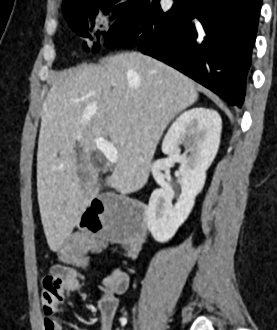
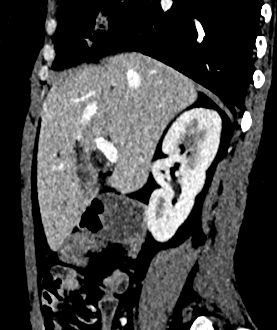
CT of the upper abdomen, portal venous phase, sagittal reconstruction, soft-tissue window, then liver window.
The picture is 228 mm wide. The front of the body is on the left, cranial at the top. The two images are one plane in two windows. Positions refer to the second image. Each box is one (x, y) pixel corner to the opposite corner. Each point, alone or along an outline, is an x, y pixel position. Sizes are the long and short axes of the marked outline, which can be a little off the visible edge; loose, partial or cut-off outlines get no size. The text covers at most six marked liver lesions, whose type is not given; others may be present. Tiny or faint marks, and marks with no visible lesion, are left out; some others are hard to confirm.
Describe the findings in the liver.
There is a hypoattenuating lesion in the liver.
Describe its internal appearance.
It measures about 60 HU against about 95 HU in the liver around it. It is partially enhancing, ranging from about 25 to 85 HU.
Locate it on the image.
It lies at (86, 165).